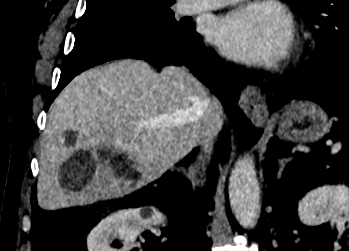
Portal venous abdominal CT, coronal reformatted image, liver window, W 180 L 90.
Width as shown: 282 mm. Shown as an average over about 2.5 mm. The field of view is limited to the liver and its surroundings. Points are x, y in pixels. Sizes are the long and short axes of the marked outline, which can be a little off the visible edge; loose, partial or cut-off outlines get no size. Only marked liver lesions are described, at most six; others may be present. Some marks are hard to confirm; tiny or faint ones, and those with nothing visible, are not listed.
On this image: Large hypoattenuating lesion in the right lobe. Its attenuation is about 45 HU; the adjacent liver is about 95 HU. It is partially enhancing, ranging from about 20 to 85 HU. It could be a cluster of lesions or two adjacent lesions that have merged. Position: (94, 173).
Summary: Large hypoattenuating lesion in the right lobe.